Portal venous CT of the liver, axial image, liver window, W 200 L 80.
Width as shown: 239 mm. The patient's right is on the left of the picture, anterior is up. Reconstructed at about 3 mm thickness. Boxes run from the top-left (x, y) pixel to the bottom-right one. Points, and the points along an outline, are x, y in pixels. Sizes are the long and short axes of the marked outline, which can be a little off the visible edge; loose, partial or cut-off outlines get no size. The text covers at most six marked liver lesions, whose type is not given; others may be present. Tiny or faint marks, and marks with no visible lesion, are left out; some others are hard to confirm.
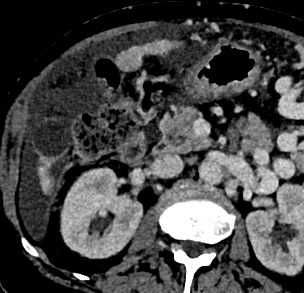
Rounded lesion in the right hepatic lobe, about 28 by 27 mm. Position: (35, 121) to (68, 155).